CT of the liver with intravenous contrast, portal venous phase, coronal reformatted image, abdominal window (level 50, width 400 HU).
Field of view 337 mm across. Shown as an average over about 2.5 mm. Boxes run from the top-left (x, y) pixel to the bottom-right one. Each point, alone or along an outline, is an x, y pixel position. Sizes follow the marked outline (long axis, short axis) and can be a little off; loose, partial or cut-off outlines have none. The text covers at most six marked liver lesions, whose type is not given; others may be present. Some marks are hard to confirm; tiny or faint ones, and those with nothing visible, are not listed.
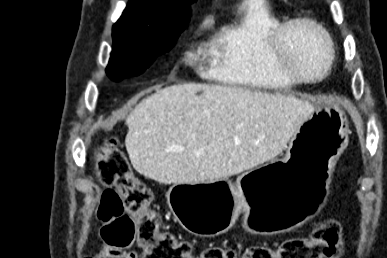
On this image: There is a hypoattenuating lesion in the liver, measuring about 6 by 4 mm. Position: (196, 90) to (201, 95).
Impression: Hypoattenuating lesion in the liver, 6 mm on this plane.